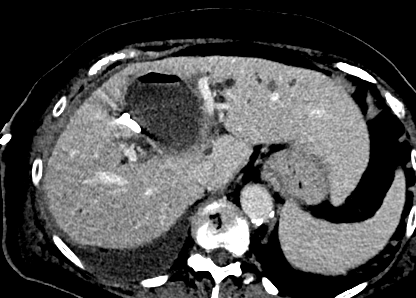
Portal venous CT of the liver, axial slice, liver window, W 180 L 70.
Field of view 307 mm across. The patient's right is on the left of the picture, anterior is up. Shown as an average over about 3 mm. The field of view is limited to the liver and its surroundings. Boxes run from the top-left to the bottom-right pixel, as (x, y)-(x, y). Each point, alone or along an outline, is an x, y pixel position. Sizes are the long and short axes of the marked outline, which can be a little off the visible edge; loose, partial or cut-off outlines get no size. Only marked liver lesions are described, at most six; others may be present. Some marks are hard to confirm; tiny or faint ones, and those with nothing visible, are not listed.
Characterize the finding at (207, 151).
Hypoattenuating focal lesion in the liver, about 6 mm.
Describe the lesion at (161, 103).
Oval hypoattenuating focal lesion in the liver, about 65 by 45 mm. It measures about 20 HU against about 80 HU in the liver around it. It is heterogeneous.